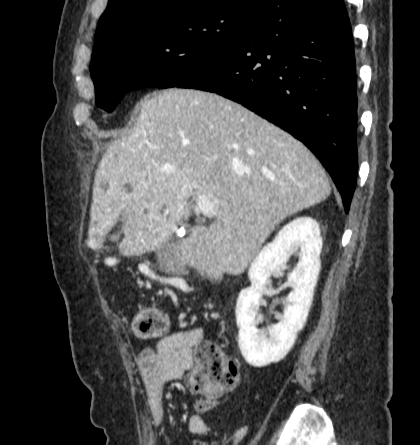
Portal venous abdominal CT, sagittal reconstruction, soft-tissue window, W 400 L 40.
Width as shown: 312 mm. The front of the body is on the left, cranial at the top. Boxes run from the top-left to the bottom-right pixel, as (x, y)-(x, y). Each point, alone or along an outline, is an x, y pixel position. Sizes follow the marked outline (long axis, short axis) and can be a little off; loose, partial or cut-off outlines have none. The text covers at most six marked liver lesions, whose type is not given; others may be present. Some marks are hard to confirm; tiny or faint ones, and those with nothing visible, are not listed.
- Findings: Three focal liver lesions are marked on this plane. (1) 0.8 cm hypoattenuating lesion in the liver, outline (103, 181) (106, 181) (108, 183) (107, 189) (100, 188) (99, 185). (2) Hypoattenuating lesion, 0.8 x 0.6 cm, in the liver, outline (125, 183) (129, 183) (132, 187) (131, 192) (127, 192) (124, 188). (3) Hypoattenuating lesion, in the liver, at (98, 236). Lesions 1 and 2 are too small to characterize.
- Impression: Multiple liver lesions. All are hypoattenuating to the liver.